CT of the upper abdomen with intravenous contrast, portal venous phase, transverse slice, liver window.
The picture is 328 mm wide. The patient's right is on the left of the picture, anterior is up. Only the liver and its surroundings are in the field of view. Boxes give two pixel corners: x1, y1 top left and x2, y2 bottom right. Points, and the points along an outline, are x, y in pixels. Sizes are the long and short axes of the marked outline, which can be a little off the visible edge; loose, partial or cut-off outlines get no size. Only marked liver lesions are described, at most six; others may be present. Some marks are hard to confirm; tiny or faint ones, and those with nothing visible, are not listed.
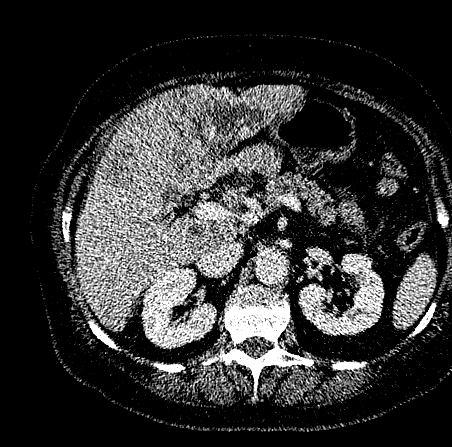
On this image: This slice shows at least four marked areas, which belong to at least three liver lesions. (1a) Large hypoattenuating part mostly in the left hepatic lobe, abutting the liver capsule, at (218, 125). (1b) Hypoattenuating part, in the right hepatic lobe, at (115, 169). (2) Poorly enhancing, hypoattenuating lesion, in the liver, at (171, 195). This slice passes near its upper end. (3) Poorly enhancing, hypoattenuating focal lesion in the liver, at (194, 231). Part 1a is hypoattenuating to the liver parenchyma by about 30 HU (50 versus 80 HU).
Summary: Multiple liver lesions in both lobes. All are hypoattenuating to the liver.